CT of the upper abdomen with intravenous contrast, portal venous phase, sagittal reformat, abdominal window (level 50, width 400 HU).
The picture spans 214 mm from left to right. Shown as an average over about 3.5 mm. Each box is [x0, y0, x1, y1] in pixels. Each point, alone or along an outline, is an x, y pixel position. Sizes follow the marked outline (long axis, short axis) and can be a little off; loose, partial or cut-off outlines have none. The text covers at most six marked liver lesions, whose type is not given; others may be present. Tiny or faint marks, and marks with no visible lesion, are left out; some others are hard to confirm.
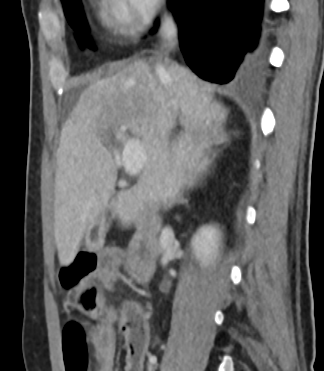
On this image: This plane shows a lobulated hypoattenuating mass in the liver. It is hypoattenuating to the liver parenchyma by about 20 HU (75 versus 95 HU). It could be a cluster of lesions or two adjacent lesions that have merged. Location on the image: (122, 102).
IMPRESSION: Lobulated hypoattenuating mass in the liver on this plane.